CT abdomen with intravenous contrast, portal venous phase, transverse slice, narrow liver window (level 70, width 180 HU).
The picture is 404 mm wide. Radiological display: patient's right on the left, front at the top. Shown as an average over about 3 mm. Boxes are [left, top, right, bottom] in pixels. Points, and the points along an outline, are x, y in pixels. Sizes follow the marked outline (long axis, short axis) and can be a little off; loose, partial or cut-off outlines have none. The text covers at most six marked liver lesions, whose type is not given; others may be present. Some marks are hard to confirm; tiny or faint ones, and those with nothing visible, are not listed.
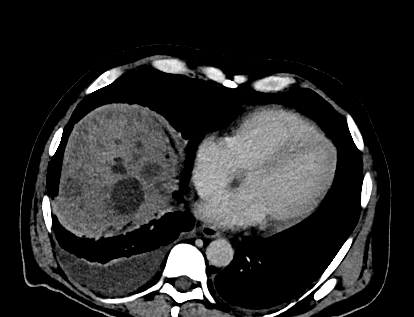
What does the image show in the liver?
This slice shows at least four marked areas that join into one lesion outside it. (1a) Large hypoattenuating part in the liver, at (125, 197). It is larger on the slices below. (1b) Round hypoattenuating part, in the right lobe, at (72, 189). It is larger on the slices below. (1c) Hypoattenuating part in the liver, at (138, 144). It is larger on the slices below. (1d) Part in the left hepatic lobe, at (167, 156). This slice passes near its upper end.
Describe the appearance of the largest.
Part 1a's attenuation is about 15 HU; the adjacent liver is about 50 HU. It could be a cluster of lesions or two adjacent lesions that have merged.